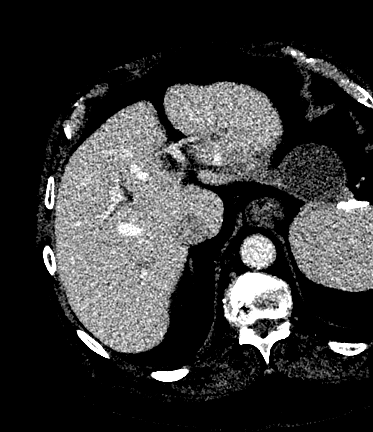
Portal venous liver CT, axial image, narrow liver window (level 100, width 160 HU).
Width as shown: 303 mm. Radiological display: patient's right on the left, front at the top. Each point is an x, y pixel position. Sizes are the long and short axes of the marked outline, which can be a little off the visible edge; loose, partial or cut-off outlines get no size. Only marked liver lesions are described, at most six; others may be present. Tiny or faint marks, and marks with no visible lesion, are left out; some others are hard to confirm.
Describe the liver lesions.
A poorly enhancing, hypoattenuating lesion is seen in the left lobe; it measures about 57 by 47 mm on this slice.
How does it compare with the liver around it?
It is hypoattenuating to the liver parenchyma by about 70 HU (50 versus 120 HU).